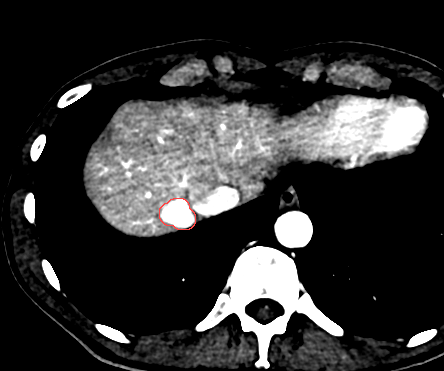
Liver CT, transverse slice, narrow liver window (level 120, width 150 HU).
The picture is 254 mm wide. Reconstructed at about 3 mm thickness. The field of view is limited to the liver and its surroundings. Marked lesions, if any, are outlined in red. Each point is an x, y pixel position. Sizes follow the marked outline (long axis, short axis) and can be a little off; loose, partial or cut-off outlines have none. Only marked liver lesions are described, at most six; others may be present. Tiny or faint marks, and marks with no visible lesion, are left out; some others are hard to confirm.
On this image: This slice shows an oval markedly hyperattenuating lesion mostly in the right hepatic lobe, abutting the liver capsule, about 21 x 16 mm.
Conclusion: Oval markedly hyperattenuating lesion mostly in the right hepatic lobe, 2.1 cm on this slice.